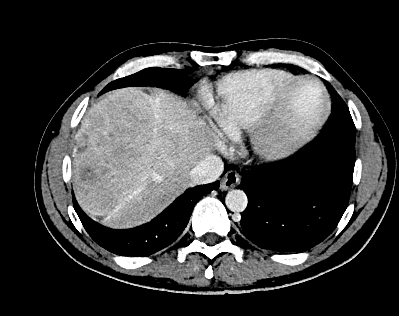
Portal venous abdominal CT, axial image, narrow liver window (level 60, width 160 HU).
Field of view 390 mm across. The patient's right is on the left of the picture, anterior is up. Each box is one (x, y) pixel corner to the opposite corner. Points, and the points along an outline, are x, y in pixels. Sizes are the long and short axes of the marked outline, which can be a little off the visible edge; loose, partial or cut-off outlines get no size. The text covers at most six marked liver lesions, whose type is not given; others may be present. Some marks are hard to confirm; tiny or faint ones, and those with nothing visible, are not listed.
{"findings": "There is an almost isoattenuating lesion mostly in the right hepatic lobe, measuring about 12.4 x 7.6 cm.", "appearance": "It measures about 80 HU against about 85 HU in the liver around it.", "position": "122,91 136,91 141,93 150,101 153,107 154,127 152,155 143,179 140,185 134,191 124,195 115,206 109,209 94,210 85,206 79,200 75,192 75,178 77,174 77,136 80,126 85,118 99,104.", "impression": "Almost isoattenuating lesion, 12.4 cm, mostly in the right hepatic lobe."}